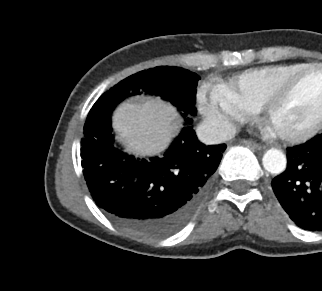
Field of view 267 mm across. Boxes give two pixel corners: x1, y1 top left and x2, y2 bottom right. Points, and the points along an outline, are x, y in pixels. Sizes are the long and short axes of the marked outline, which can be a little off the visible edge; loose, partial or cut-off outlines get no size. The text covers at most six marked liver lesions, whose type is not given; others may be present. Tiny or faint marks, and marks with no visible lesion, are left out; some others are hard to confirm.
Abdominal CT, axial slice, abdominal window (level 50, width 400 HU).
There is a hypoattenuating lesion in the right hepatic lobe, toward the front. It is larger on the slices below. It lies at (140, 98).